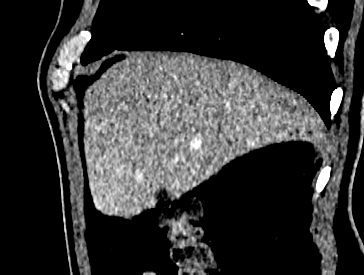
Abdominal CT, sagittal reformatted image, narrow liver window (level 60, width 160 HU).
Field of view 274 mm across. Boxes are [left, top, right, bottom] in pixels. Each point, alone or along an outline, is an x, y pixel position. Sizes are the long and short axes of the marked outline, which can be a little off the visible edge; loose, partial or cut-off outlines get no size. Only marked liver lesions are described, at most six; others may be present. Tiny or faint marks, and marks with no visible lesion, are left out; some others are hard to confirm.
On this image: Two marked liver lesions are seen on this plane. (1) Hypoattenuating focal lesion, 11 by 10 mm, in the right liver lobe, abutting the liver capsule, within [156, 187, 168, 200]. (2) Hypoattenuating lesion, 4 mm, in the right lobe, toward the back, within [306, 131, 311, 134]. Lesion 2 is too small to characterize. Lesion 1 is hypoattenuating to the liver parenchyma by about 90 HU (-15 versus 75 HU). Its margin is well defined.
Impression: Multiple liver lesions in the right lobe, up to 1.1 cm here.